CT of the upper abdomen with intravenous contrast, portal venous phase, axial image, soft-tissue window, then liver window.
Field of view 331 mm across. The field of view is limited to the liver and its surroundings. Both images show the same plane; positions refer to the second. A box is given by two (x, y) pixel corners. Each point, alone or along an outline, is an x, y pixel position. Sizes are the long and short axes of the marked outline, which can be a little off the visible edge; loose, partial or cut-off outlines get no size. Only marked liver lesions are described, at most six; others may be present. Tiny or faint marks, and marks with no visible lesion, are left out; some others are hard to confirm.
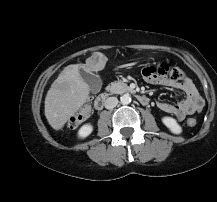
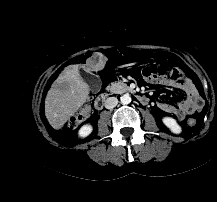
Description: One marked liver lesion appears as two separate parts on this slice. (1a) Ovoid hypoattenuating part, in the liver, at (95, 61). This slice passes near its lower end. (1b) Hypoattenuating part in the right lobe, at (64, 85). This slice passes near its lower end. Part 1a is hypoattenuating to the liver parenchyma by about 20 HU (70 versus 90 HU).